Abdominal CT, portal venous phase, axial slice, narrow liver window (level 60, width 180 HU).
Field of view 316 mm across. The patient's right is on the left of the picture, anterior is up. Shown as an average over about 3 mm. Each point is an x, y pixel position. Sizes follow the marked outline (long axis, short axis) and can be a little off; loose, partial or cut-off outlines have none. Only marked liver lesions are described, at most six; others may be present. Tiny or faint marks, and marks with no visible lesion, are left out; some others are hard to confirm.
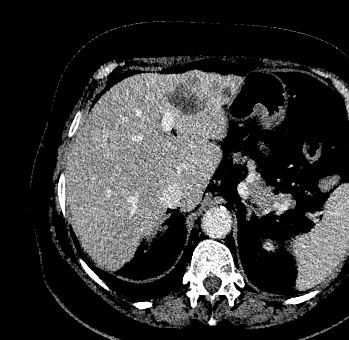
- Findings: Two marked liver lesions are seen on this slice. (1) Poorly enhancing, hypoattenuating lesion, in the left hepatic lobe, at (183, 98). (2) 10 by 9 mm rounded hypoattenuating lesion in the left hepatic lobe, at (226, 92).
- Appearance: Lesion 1 measures about 35 HU against about 80 HU in the liver around it. Its outline is notched, as when neighboring lesions touch.
- Impression: Multiple liver lesions in the left lobe.